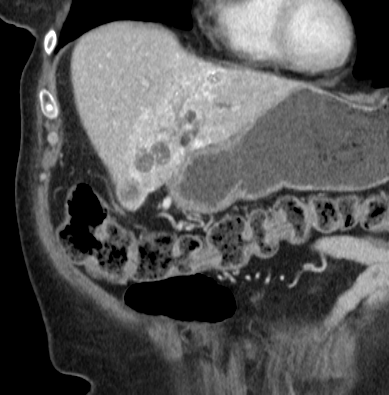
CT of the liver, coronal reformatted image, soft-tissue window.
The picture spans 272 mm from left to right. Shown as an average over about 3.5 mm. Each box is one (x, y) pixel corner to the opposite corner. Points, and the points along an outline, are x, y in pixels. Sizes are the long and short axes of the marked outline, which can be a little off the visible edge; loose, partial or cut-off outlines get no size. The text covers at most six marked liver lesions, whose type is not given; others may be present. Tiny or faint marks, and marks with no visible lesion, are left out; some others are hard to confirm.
{"findings": "This plane shows two marked liver lesions. (1) Hypoattenuating lesion, in the liver, at (146, 160). (2) Rounded hypoattenuating lesion, 15 by 14 mm, in the right liver lobe, within (120, 180) to (140, 199).", "appearance": "Lesion 1 is hypoattenuating to the liver parenchyma by about 75 HU (60 versus 135 HU). It is heterogeneous, ranging from about 30 to 130 HU. It is well circumscribed.", "impression": "Multiple liver lesions."}